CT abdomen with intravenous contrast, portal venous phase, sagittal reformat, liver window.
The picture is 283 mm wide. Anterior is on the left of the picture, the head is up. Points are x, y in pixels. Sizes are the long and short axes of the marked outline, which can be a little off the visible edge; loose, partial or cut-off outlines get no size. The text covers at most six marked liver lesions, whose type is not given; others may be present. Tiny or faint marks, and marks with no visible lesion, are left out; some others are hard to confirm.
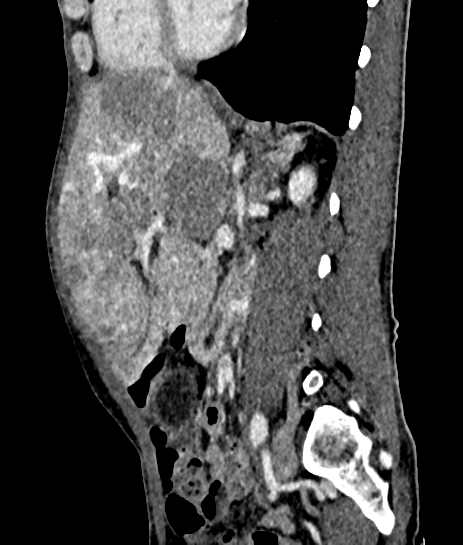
FINDINGS: There are five marked areas on this plane; they are parts of three liver lesions. (1) 57 by 39 mm hypoattenuating lesion in the left lobe, at (132, 101). (2a) Hypoattenuating part in the liver, at (193, 184). Only its margin lies in this plane. (2b) Faintly hypoattenuating part, in the left hepatic lobe, at (116, 235). Only its margin lies in this plane. (2c) Hypoattenuating part in the left liver lobe, at (79, 272). Only its margin lies in this plane. (3) Hypoattenuating lesion, in the left lobe, at (107, 331). Lesion 1's attenuation is about 85 HU; the adjacent liver is about 110 HU.
Conclusion: Multiple liver lesions. All are hypoattenuating to the liver.